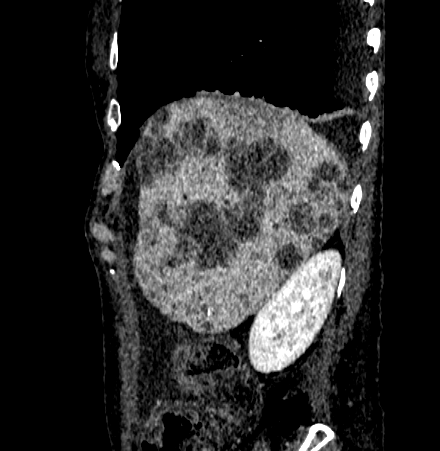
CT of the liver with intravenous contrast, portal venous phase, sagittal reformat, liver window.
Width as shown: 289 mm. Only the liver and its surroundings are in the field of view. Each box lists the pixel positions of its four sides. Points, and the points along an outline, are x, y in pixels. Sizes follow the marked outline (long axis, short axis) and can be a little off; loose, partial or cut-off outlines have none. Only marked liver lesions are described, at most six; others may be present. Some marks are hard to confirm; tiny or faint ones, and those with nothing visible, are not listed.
Description: This plane shows four marked areas, which belong to two liver lesions. (1a) Large hypoattenuating part, in the right liver lobe, at (206, 236). (1b) Hypoattenuating part, in the right hepatic lobe, toward the back, at (326, 186). (1c) 2.0 x 1.9 cm poorly enhancing, hypoattenuating part in the right liver lobe, toward the back, outline (288, 242) (292, 242) (297, 245) (303, 256) (300, 266) (292, 272) (280, 269) (275, 258) (277, 248) (280, 245) (287, 244). (2) 0.7 cm hypoattenuating lesion in the right lobe, outline (204, 322) (210, 323) (211, 327) (209, 330) (204, 330) (202, 327). Lesion 2 is too small to characterize. Part 1a is hypoattenuating to the liver parenchyma by about 55 HU (60 versus 115 HU). It is partially enhancing, ranging from about 30 to 95 HU. It may consist of adjoining lesions.
Conclusion: Multiple liver lesions in the right lobe. All are hypoattenuating to the liver.